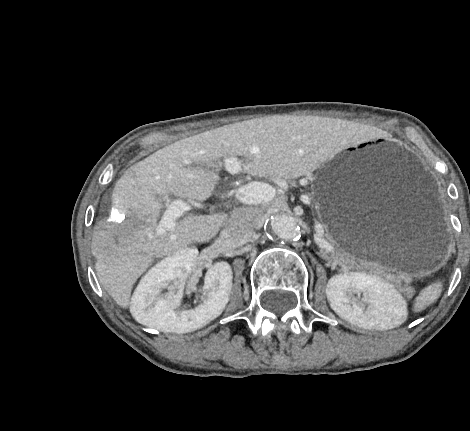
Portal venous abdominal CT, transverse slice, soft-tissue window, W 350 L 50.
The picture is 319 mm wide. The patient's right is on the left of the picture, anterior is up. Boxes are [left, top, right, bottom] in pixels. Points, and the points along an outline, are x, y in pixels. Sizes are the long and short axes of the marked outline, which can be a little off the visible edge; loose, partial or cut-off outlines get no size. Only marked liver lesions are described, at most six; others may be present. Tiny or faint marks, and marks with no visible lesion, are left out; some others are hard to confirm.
FINDINGS: A hypoattenuating lesion is seen in the right hepatic lobe. It is hypoattenuating to the liver parenchyma by about 25 HU (85 versus 110 HU). It contains markedly hyperattenuating material (over 500 HU) at (117, 218). Position: (113, 237).
Impression: Hypoattenuating lesion in the right hepatic lobe on this slice.